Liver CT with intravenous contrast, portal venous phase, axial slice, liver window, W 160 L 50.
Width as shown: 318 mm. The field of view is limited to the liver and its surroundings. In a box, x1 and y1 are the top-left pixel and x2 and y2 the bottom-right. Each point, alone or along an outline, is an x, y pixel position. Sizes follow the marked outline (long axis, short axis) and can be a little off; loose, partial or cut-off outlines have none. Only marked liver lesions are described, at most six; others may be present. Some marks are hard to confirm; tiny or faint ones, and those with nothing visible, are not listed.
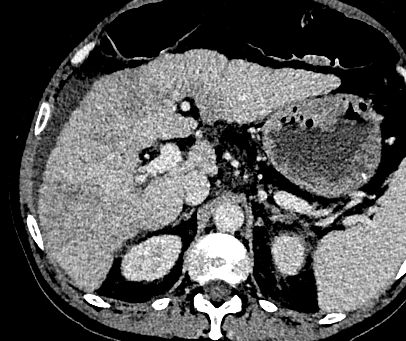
On this image: This slice shows at least two marked liver lesions. (1) Slightly hypoattenuating mass, in the liver, subcapsular, at (139, 99). (2) Slightly hypoattenuating focal lesion, in the left lobe, at (196, 89). It is larger on the slices below. Lesion 1 is hypoattenuating to the liver parenchyma by about 10 HU (60 versus 70 HU). It could be a cluster of lesions or two adjacent lesions that have merged.
Impression: Multiple liver lesions.